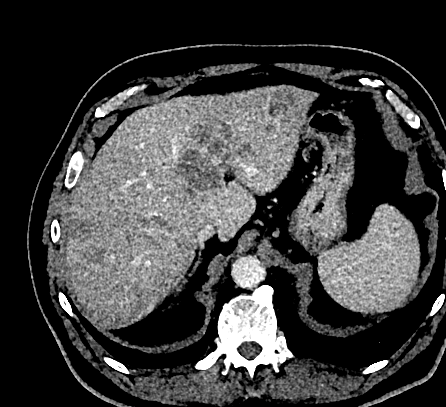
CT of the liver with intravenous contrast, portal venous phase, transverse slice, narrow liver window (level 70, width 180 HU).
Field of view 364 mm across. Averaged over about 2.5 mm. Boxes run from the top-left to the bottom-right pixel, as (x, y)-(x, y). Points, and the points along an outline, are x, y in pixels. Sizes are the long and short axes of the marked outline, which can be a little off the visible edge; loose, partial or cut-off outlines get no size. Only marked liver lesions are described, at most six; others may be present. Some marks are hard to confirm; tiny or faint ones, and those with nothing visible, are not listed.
Three marked liver lesions are seen on this slice. (1) Lobulated hypoattenuating lesion mostly in the left hepatic lobe, 67 x 49 mm overall, outline (213, 118) (227, 124) (241, 142) (249, 145) (250, 152) (244, 156) (235, 156) (220, 165) (220, 184) (217, 188) (197, 191) (191, 195) (186, 190) (185, 180) (176, 174) (175, 170) (180, 156) (186, 150) (197, 148) (193, 136) (195, 129). (2) 28 x 26 mm round mildly hypoattenuating lesion in the left lobe, within (268, 90)-(300, 122). (3) Hypoattenuating lesion, 5 mm, in the left hepatic lobe, within (266, 126)-(271, 130). Lesion 3 is too small to characterize. Lesion 1 is hypoattenuating to the liver parenchyma by about 25 HU (65 versus 90 HU). It could be a cluster of lesions or two adjacent lesions that have merged.